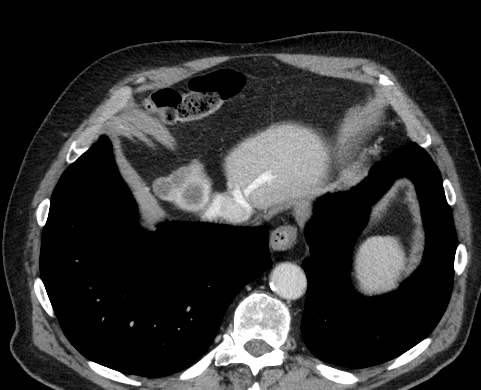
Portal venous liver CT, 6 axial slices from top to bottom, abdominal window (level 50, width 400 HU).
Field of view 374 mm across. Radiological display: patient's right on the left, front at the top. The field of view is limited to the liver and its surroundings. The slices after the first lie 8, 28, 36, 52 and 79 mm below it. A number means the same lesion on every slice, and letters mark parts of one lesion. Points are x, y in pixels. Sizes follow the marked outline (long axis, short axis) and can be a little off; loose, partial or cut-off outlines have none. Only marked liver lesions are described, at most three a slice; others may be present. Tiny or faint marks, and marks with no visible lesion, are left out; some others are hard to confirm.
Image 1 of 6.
(1) There is a lobulated hypoattenuating mass in the liver, subcapsular. It is larger on the slices below. Its attenuation is about 60 HU; the adjacent liver is about 130 HU. It enhances only in part, measuring from about 35 to 115 HU. It lies at (191, 192).
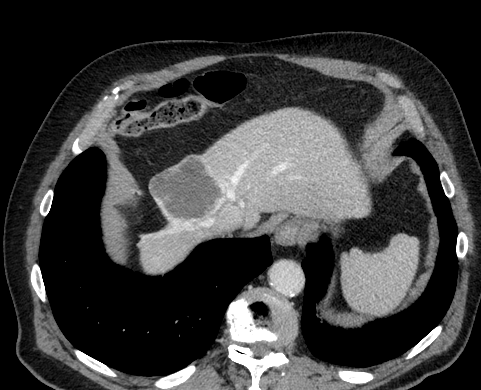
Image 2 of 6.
(1) A round hypoattenuating, poorly enhancing mass is seen in the liver, subcapsular; it measures about 5.4 x 4.7 cm on this slice. It measures about 40 HU against about 135 HU in the liver around it.
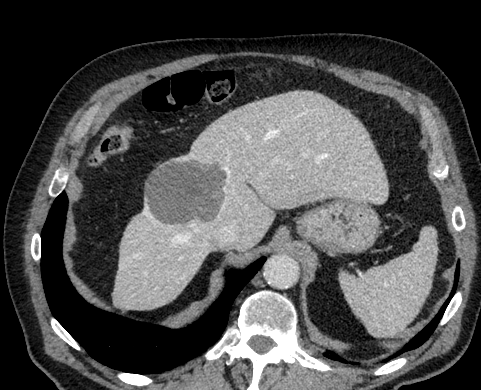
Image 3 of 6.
(1) An ovoid hypoattenuating lesion is seen in the liver, subcapsular; it measures about 6.6 x 5.0 cm on this slice. It measures about 40 HU against about 130 HU in the liver around it. It is well circumscribed.
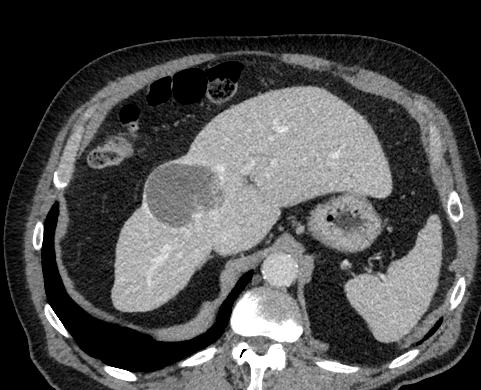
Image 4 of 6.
(1) Hypoattenuating, poorly enhancing mass in the liver, subcapsular, about 6.1 x 4.9 cm. Its attenuation is about 45 HU; the adjacent liver is about 130 HU. It is well defined.
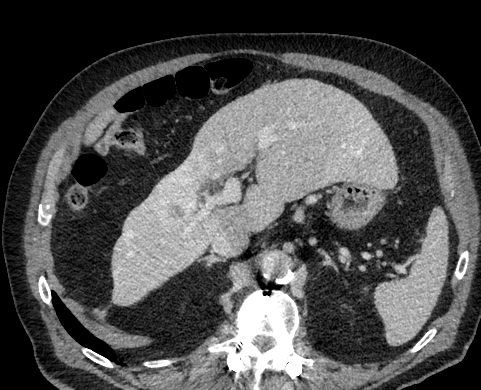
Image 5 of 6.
(1) This slice shows a hypoattenuating lesion in the liver. It is larger on the slices above. It lies at (176, 210).
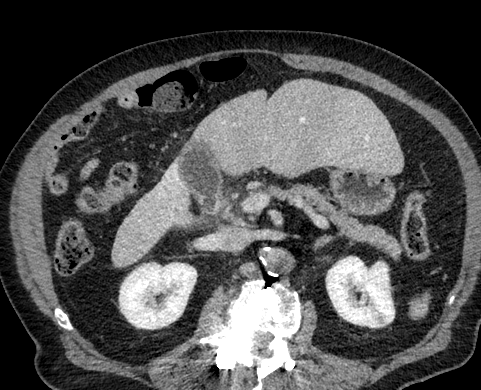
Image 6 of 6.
No focal liver lesion is marked on this slice. Liver attenuation is about 120 HU.
Summary: One marked liver lesion is seen on these slices. It is 6.3 x 5.4 x 5.6 cm in extent (transverse x anteroposterior x craniocaudal), about 95 mL.